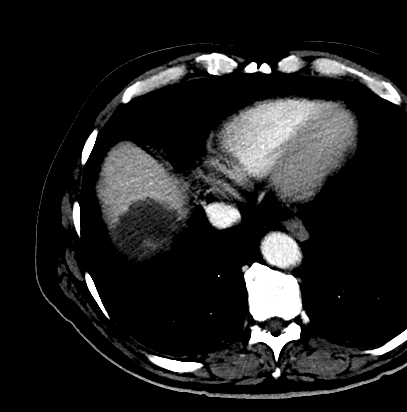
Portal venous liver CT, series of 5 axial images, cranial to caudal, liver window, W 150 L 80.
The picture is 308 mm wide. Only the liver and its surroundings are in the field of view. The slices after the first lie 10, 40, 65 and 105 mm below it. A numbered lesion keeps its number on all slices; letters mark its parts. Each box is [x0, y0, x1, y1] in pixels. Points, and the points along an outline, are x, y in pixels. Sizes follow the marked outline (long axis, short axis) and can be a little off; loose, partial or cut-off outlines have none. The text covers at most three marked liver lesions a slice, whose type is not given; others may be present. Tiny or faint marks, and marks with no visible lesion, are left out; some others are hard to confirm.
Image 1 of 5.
(1) A hypoattenuating mass is seen in the right liver lobe. It measures about 30 HU against about 85 HU in the liver around it. Location on the image: (149, 224).
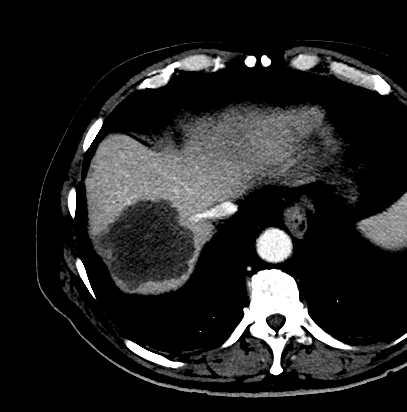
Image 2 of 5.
(1) Large hypoattenuating mass in the right lobe. Its attenuation is about 25 HU; the adjacent liver is about 85 HU. It is well circumscribed. It lies at (150, 244).
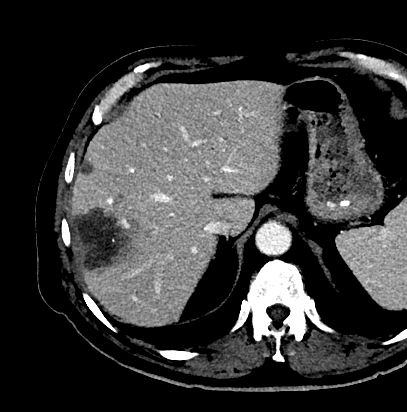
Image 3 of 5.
This slice shows two marked liver lesions. (1) Poorly enhancing, hypoattenuating lesion, 48 by 44 mm, in the right liver lobe, within [72, 208, 130, 269]. (2) Round hypoattenuating, poorly enhancing lesion, 10 by 9 mm, in the right hepatic lobe, within [80, 162, 92, 173]. Lesion 1 measures about 35 HU against about 85 HU in the liver around it.
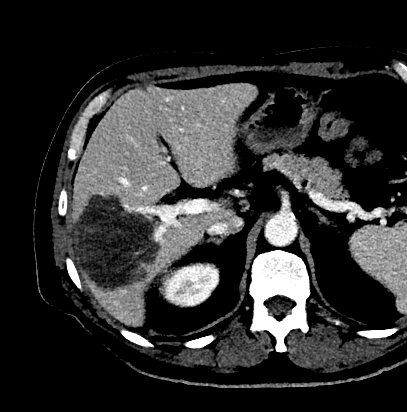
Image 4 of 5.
(1) A hypoattenuating mass lesion is seen in the right hepatic lobe; it measures about 74 by 67 mm on this slice. It is hypoattenuating to the liver parenchyma by about 60 HU (30 versus 90 HU). It lies within [70, 195, 158, 289].
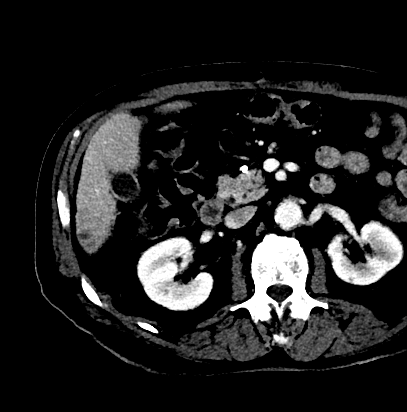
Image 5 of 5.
(1) This slice shows a hypoattenuating focal lesion in the right lobe. It is larger on the slices above. It is hypoattenuating to the liver parenchyma by about 40 HU (40 versus 80 HU). Location on the image: (85, 237).
IMPRESSION: Two marked liver lesions are seen on these slices in the right lobe.